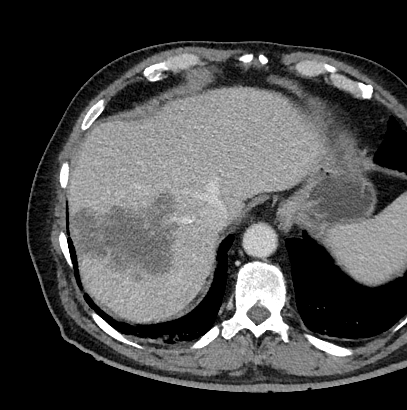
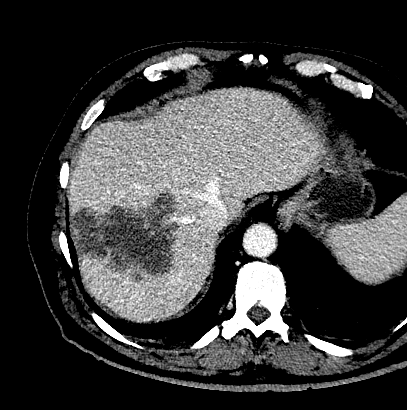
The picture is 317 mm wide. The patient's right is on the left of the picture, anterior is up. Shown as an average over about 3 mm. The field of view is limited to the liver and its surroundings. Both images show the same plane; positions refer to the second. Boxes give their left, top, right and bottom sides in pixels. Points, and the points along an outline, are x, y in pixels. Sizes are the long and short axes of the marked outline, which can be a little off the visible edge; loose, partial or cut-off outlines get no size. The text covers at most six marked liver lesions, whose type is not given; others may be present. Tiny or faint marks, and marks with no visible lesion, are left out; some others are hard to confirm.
Portal venous liver CT, axial image, soft-tissue window, then liver window.
Hypoattenuating, poorly enhancing mass in the right lobe, about 86 by 72 mm overall. It is hypoattenuating to the liver parenchyma by about 55 HU (40 versus 95 HU). Its outline is notched, as when neighboring lesions touch. Location on the image: left=72, top=190, right=176, bottom=280.